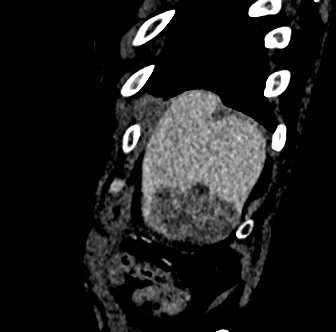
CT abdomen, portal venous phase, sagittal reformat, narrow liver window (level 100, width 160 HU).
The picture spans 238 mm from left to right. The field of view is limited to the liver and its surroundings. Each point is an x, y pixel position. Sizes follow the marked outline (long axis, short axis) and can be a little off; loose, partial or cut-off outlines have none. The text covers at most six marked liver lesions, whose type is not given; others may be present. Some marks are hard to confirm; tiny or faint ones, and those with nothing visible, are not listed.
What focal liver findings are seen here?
Hypoattenuating lesion in the right hepatic lobe, about 62 by 43 mm.
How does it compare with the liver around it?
It is hypoattenuating to the liver parenchyma by about 40 HU (70 versus 110 HU).